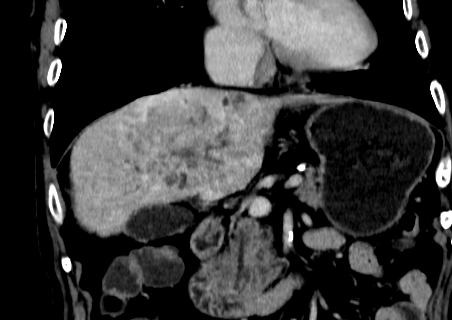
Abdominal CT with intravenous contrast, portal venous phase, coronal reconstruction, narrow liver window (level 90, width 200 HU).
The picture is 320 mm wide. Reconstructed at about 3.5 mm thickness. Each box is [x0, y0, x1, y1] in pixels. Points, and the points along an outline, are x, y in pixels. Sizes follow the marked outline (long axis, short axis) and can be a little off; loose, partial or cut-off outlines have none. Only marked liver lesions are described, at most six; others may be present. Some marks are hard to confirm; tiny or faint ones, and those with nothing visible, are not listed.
{"findings": "A large lobulated lesion with heterogeneous enhancement is seen in the liver.", "appearance": "Its values run from about 65 to 120 HU. It may consist of adjoining lesions.", "position": "It lies at (187, 130).", "impression": "Large lobulated lesion with heterogeneous enhancement in the liver on this plane."}